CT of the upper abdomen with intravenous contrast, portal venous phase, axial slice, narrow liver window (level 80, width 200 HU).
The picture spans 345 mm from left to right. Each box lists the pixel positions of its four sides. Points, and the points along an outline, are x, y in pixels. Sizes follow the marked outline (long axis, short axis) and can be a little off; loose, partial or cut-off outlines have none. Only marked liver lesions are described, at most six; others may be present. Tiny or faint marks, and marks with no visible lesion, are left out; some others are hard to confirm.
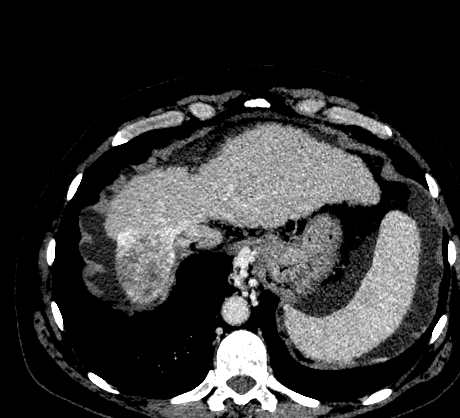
- Findings: This slice shows a hypoattenuating lesion mainly in the right lobe, about 4.7 x 3.8 cm.
- Appearance: It is hypoattenuating to the liver parenchyma by about 30 HU (85 versus 115 HU).
- Position: left=117, top=237, right=170, bottom=298.
- Impression: Hypoattenuating lesion mainly in the right lobe, 4.7 cm on this slice.